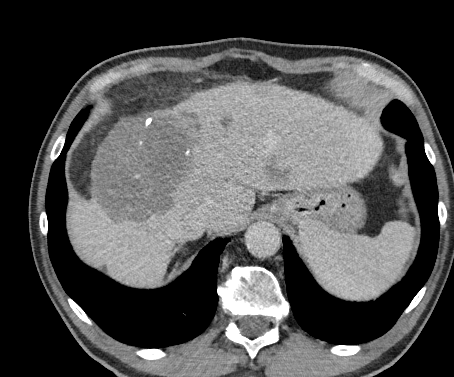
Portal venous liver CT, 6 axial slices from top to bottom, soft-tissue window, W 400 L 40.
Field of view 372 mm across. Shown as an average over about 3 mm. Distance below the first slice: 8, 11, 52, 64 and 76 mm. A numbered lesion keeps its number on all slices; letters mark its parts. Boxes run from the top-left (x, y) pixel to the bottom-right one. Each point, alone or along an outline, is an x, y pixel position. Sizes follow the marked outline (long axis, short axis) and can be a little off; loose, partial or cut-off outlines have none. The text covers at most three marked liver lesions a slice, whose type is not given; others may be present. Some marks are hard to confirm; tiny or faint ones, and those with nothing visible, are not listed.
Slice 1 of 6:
Four marked liver lesions are seen on this slice. (1) Hypoattenuating mass, 111 x 73 mm, mostly in the right hepatic lobe, subcapsular, within (92, 112) to (200, 222). (2) Hypoattenuating, poorly enhancing lesion, 25 x 20 mm, in the left lobe, within (265, 157) to (290, 185). (3) Hypoattenuating lesion, in the left liver lobe, at (262, 90). It is larger on the slices below. Lesion 1 measures about 50 HU against about 100 HU in the liver around it. It contains markedly hyperattenuating material (over 500 HU) at (150, 119).
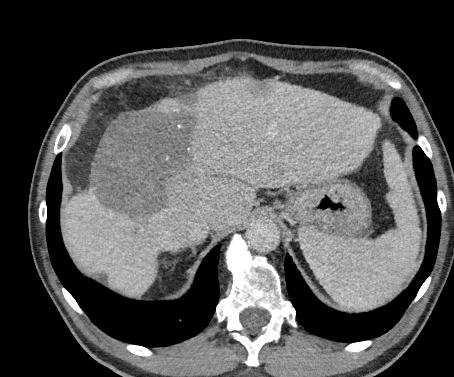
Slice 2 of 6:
At least three marked liver lesions are seen on this slice. (1) Hypoattenuating, poorly enhancing mass lesion, 106 x 71 mm, mainly in the right lobe, subcapsular, within (91, 109) to (196, 219). (3) 22 x 16 mm oval hypoattenuating lesion in the left lobe, abutting the liver capsule, within (247, 79) to (272, 97). (4) Hypoattenuating lesion, in the right hepatic lobe, posteriorly, at (104, 277). Lesion 1 measures about 45 HU against about 95 HU in the liver around it.
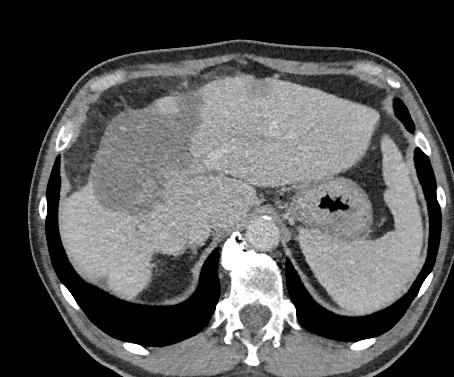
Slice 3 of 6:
Two marked liver lesions are seen on this slice. (1) 116 x 69 mm hypoattenuating, poorly enhancing lesion mainly in the right lobe, abutting the liver capsule, within (91, 99) to (198, 217). (3) Hypoattenuating focal lesion, 22 x 16 mm, in the left hepatic lobe, subcapsular, within (246, 78) to (272, 97). Lesion 1 measures about 45 HU against about 95 HU in the liver around it.
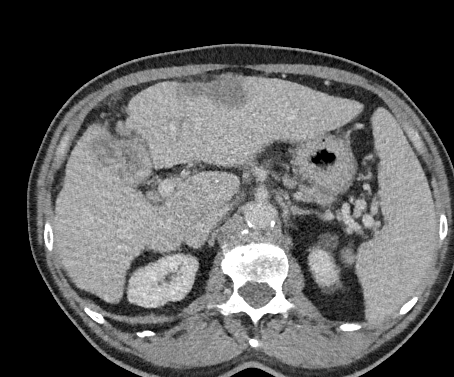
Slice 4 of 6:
This slice shows two marked areas that join into one lesion outside it. (1a) Lobulated hypoattenuating part, 56 x 37 mm overall, in the right lobe, within (88, 127) to (148, 177). (1b) 57 x 27 mm hypoattenuating, poorly enhancing part mostly in the left hepatic lobe, subcapsular, within (177, 75) to (246, 107). Part 1a is hypoattenuating to the liver parenchyma by about 35 HU (65 versus 100 HU). Its outline is notched, as when neighboring lesions touch.
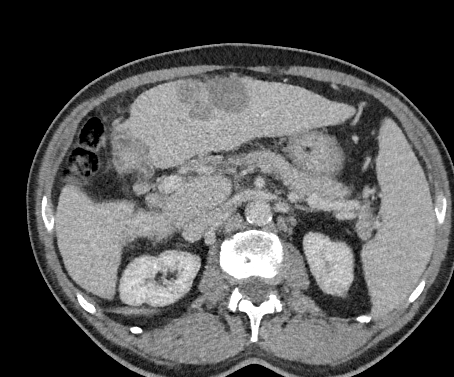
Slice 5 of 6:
One marked liver lesion appears as two separate parts on this slice. (1a) Large lobulated hypoattenuating, poorly enhancing part mainly in the left lobe, abutting the liver capsule, at (228, 93). It is larger on the slices above. (1b) Hypoattenuating part in the right hepatic lobe, at (135, 147). It is larger on the slices above. Part 1a is hypoattenuating to the liver parenchyma by about 50 HU (55 versus 105 HU). It could be a cluster of lesions or two adjacent lesions that have merged.
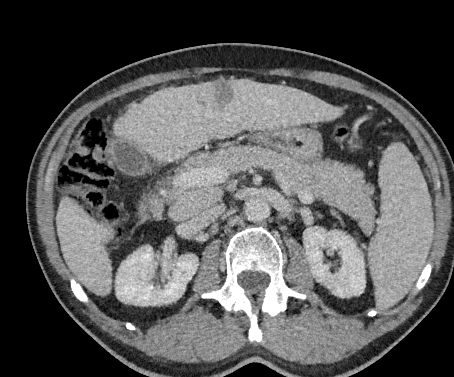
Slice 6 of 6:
(1) This slice shows a hypoattenuating, poorly enhancing lesion in the left hepatic lobe. It is larger on the slices above. It is hypoattenuating to the liver parenchyma by about 55 HU (50 versus 105 HU). Its margin is well defined. It lies at (224, 94).
IMPRESSION: These slices show five marked liver lesions in both lobes.